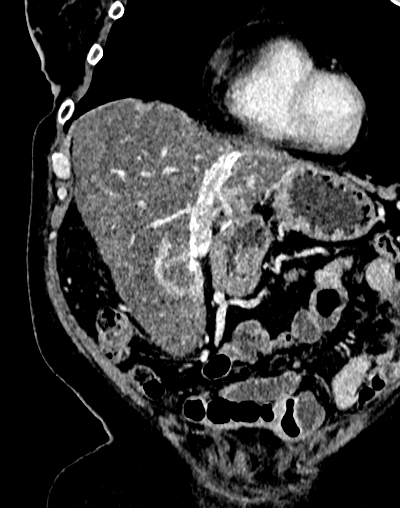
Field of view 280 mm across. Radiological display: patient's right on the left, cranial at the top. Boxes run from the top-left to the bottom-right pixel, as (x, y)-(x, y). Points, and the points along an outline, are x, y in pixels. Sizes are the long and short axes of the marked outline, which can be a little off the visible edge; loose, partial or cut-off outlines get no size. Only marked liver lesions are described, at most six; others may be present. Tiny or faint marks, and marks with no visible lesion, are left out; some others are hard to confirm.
Abdominal CT, coronal reformatted image, narrow liver window (level 40, width 200 HU).
Lesion in the liver. Its attenuation is heterogeneous, from about 10 to 80 HU. It lies at (178, 275).